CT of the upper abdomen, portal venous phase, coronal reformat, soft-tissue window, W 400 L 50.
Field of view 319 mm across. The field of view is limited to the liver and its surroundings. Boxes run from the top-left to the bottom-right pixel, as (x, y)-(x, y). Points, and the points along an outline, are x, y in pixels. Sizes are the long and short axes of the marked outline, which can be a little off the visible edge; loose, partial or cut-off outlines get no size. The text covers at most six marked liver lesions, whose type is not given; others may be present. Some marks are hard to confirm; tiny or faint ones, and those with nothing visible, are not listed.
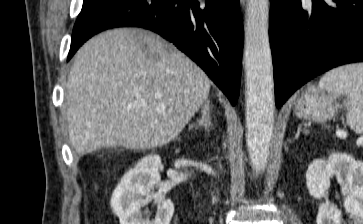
- Findings: Three marked liver lesions are seen on this plane. (1) Hypoattenuating lesion, in the right liver lobe, at (139, 40). (2) Hypoattenuating, poorly enhancing focal lesion, in the right hepatic lobe, at (153, 55). (3) Hypoattenuating lesion, in the right lobe, abutting the liver capsule, at (168, 48).
- Appearance: Lesion 1 is hypoattenuating to the liver parenchyma by about 30 HU (50 versus 80 HU).
- Impression: Multiple liver lesions in the right lobe. All are hypoattenuating to the liver.